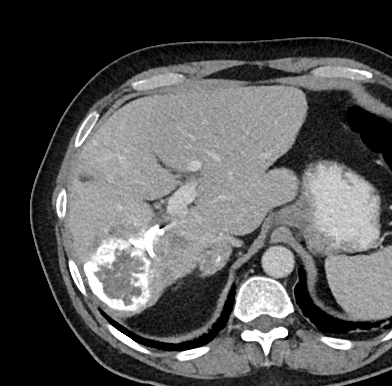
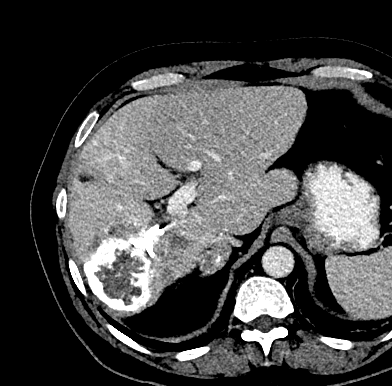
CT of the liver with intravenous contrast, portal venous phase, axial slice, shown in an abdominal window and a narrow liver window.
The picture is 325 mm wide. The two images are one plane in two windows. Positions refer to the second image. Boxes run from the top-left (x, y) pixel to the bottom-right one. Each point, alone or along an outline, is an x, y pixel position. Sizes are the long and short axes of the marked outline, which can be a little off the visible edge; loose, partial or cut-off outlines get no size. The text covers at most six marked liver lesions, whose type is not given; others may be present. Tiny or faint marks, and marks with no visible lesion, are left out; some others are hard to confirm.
This slice shows a heterogeneous lesion in the right lobe, about 8.9 x 7.3 cm. It contains markedly hyperattenuating material (over 300 HU) at (89, 267). Outline: 120,220 138,224 143,228 156,227 167,237 179,236 186,242 178,261 165,261 162,265 171,270 170,278 161,280 158,275 147,304 134,314 122,314 102,305 84,275 87,253 93,246 110,239 110,229.